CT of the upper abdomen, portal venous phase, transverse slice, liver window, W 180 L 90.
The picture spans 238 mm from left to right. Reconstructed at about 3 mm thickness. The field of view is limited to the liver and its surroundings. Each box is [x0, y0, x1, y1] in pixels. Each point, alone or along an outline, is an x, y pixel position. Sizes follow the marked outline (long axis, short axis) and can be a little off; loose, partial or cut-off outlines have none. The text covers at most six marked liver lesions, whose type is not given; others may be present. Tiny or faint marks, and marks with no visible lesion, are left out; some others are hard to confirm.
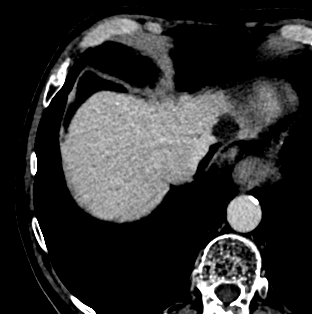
There is a rounded hypoattenuating focal lesion in the left hepatic lobe, measuring about 22 by 22 mm. It measures about 10 HU against about 105 HU in the liver around it. Position: [211, 114, 239, 142].